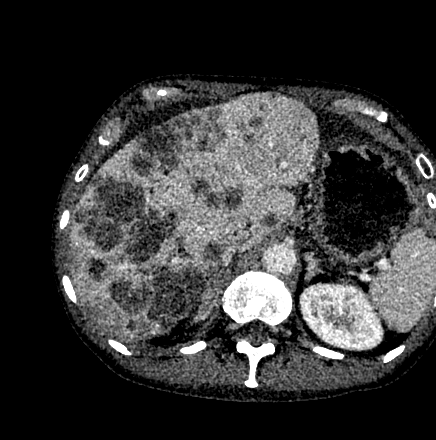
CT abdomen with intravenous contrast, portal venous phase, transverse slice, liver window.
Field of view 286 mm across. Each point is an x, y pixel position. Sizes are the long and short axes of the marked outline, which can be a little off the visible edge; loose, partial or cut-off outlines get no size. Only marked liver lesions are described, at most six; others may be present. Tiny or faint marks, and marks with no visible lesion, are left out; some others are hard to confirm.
FINDINGS: There are eight marked areas on this slice; they are parts of five liver lesions. (1a) Large lobulated hypoattenuating part, mostly in the right hepatic lobe, at (166, 295). (1b) Hypoattenuating part, 6.7 x 4.9 cm, in the right lobe, at (118, 215). (1c) Large hypoattenuating part, in the liver, at (158, 147). (1d) Hypoattenuating part in the liver, 3.4 x 1.6 cm overall, at (229, 200). (2) Hypoattenuating focal lesion, 1.6 x 1.4 cm, in the right lobe, at (97, 269). (3) 1.0 x 0.9 cm poorly enhancing, hypoattenuating focal lesion in the liver, at (270, 220). Part 1a measures about 55 HU against about 110 HU in the liver around it. It is partially enhancing, ranging from about 30 to 100 HU. It could be a cluster of lesions or two adjacent lesions that have merged.
Conclusion: Multiple liver lesions in both lobes. All are hypoattenuating to the liver.